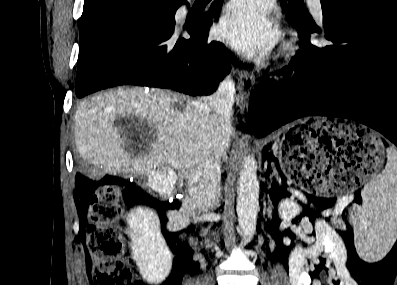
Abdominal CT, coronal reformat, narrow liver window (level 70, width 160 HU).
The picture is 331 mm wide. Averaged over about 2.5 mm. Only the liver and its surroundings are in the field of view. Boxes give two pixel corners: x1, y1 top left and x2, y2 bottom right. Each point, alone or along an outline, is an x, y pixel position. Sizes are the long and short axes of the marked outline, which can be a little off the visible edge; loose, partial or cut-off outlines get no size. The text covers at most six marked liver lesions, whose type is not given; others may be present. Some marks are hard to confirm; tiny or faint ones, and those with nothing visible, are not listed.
Description: Two focal liver lesions are marked on this plane. (1) 4.3 x 3.4 cm hypoattenuating mass lesion in the right hepatic lobe, within x1=113 y1=113 x2=157 y2=158. (2) Hypoattenuating focal lesion in the right liver lobe, at (178, 102). Lesion 1's attenuation is about 50 HU; the adjacent liver is about 95 HU.
Summary: Two liver lesions in the right lobe, the largest 4.3 cm on this plane.